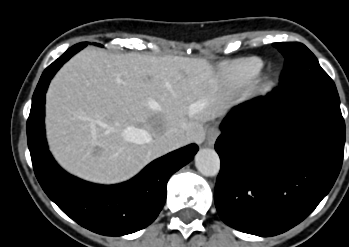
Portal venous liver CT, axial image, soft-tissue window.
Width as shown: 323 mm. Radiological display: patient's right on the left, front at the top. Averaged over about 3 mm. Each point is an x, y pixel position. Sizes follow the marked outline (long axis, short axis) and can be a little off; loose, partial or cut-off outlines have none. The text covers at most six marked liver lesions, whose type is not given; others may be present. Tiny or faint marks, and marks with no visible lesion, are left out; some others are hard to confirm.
Description: Three marked liver lesions are seen on this slice. (1) 22 by 19 mm rounded hypoattenuating lesion in the liver, at (156, 122). (2) 10 by 10 mm hypoattenuating focal lesion in the right liver lobe, at (97, 150). (3) Hypoattenuating lesion, in the liver, at (149, 77). Lesion 1 measures about 80 HU against about 115 HU in the liver around it.
Summary: Three liver lesions, the largest 2.2 cm on this slice. All are hypoattenuating to the liver.